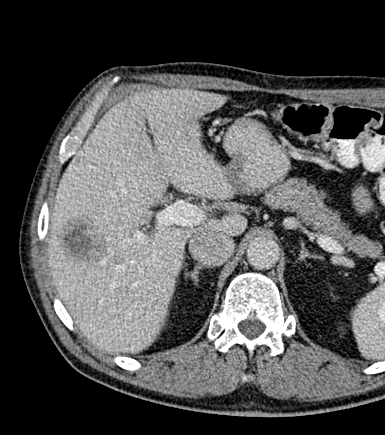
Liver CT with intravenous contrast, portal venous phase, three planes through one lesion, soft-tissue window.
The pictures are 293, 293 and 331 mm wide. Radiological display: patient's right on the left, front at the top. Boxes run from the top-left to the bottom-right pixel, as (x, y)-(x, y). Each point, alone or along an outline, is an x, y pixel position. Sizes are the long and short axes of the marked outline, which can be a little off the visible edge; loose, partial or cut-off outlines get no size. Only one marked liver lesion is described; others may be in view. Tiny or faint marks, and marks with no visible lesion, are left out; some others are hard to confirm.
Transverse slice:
Hypoattenuating lesion in the right liver lobe, about 39 x 32 mm. It measures about 60 HU against about 110 HU in the liver around it. It enhances only in part, measuring from about 20 to 95 HU. It lies within (59, 215)-(105, 262).
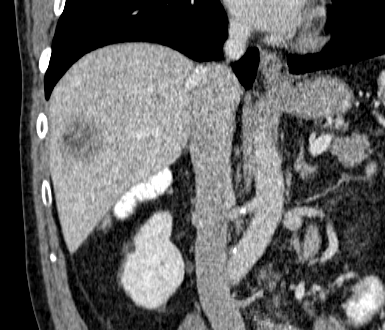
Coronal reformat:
40 x 35 mm. Location on the image: (58, 115)-(104, 162).
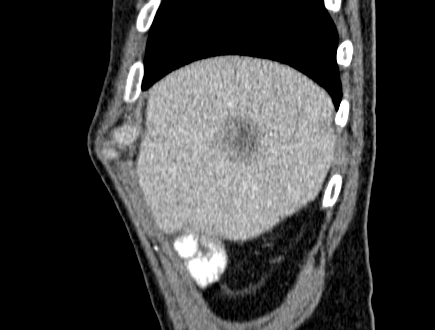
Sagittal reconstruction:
40 x 34 mm. Its bounding box is (215, 115)-(262, 162).
Summary: The lesion has a longest axial diameter of 39 mm over all slices, spans 37 mm from top to bottom and holds about 25 mL.